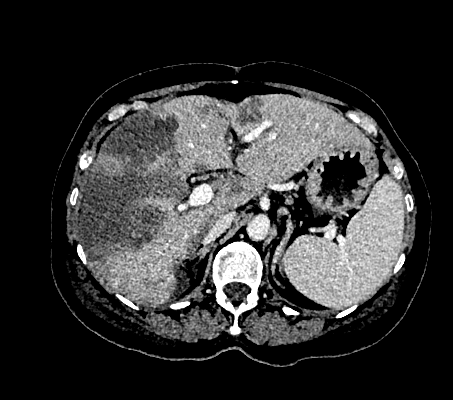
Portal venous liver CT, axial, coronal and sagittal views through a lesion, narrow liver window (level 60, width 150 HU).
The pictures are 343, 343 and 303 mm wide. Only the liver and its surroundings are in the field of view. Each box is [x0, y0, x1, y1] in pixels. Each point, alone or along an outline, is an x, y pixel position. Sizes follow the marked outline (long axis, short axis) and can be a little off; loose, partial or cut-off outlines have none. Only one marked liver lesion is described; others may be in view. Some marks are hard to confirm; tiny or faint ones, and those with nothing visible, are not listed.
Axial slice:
This slice shows a hypoattenuating, poorly enhancing focal lesion in the left liver lobe, abutting the liver capsule, about 25 x 19 mm. Its attenuation is about 50 HU; the adjacent liver is about 80 HU. Its edge follows 250,97 257,97 260,99 262,103 261,118 258,122 242,125 236,120 237,112 241,103.
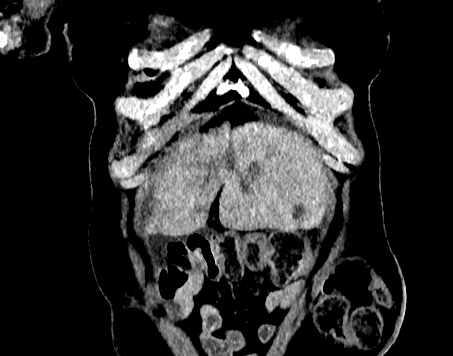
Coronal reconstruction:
Location on the image: (250, 177).
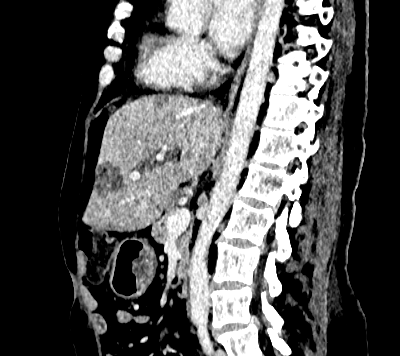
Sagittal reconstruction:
25 x 21 mm. Its edge follows 104,162 109,162 110,164 117,166 122,174 123,186 116,192 101,194 98,193 95,189 97,181 97,169 98,166 103,164.
IMPRESSION: Hypoattenuating, poorly enhancing focal lesion in the left liver lobe.